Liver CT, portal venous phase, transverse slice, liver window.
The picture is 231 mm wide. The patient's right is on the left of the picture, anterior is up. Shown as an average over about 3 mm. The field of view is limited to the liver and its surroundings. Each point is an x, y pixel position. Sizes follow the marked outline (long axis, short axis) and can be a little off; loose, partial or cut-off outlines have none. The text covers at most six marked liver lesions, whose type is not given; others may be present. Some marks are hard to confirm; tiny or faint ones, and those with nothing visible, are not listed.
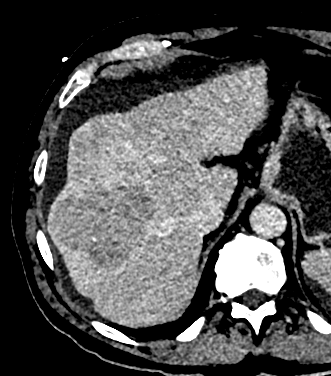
- Findings: This slice shows an oval mildly hypoattenuating lesion in the right liver lobe, about 7.3 x 5.4 cm.
- Appearance: It measures about 90 HU against about 105 HU in the liver around it.
- Impression: Oval mildly hypoattenuating lesion, 7.3 cm, in the right liver lobe.